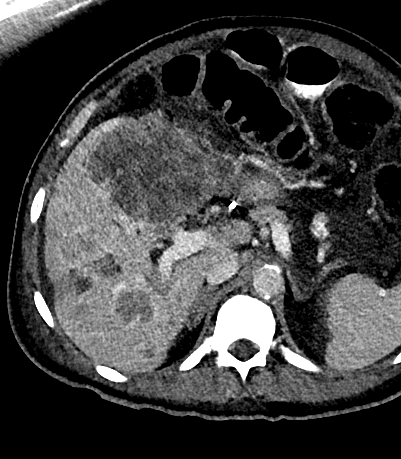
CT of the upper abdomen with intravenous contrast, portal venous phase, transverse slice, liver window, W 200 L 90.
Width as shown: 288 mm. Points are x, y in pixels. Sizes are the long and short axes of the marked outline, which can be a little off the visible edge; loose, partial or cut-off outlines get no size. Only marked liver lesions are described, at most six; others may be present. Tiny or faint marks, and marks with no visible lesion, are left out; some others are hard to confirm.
This slice shows six marked areas, which belong to four liver lesions. (1) Poorly enhancing, hypoattenuating mass, 108 by 73 mm, in the liver, at (155, 177). (2a) 28 by 26 mm hypoattenuating part in the right hepatic lobe, toward the back, at (131, 306). (3a) Poorly enhancing, hypoattenuating part, in the right hepatic lobe, at (77, 282). This slice passes near its lower end. (3b) Ovoid hypoattenuating part in the right lobe, at (107, 266). It is larger on the slices above. (2b) Hypoattenuating part, in the right lobe, at (162, 288). (4) Hypoattenuating focal lesion, 4 mm, in the right lobe, posteriorly, at (150, 354). Lesion 4 is too small to characterize. Lesion 1 measures about 55 HU against about 95 HU in the liver around it.